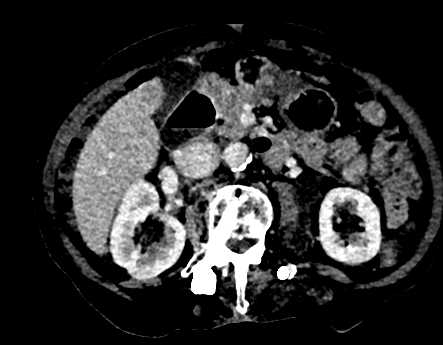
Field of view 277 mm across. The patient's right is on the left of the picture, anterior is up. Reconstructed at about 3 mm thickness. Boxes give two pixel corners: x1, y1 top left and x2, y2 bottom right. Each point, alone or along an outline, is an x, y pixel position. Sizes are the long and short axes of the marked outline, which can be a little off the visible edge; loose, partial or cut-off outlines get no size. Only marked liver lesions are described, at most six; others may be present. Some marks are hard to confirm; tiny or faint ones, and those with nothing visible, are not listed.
Portal venous CT of the liver, axial image, liver window, W 150 L 90.
There is a faintly hypoattenuating lesion in the liver, measuring about 11 x 9 mm. It measures about 90 HU against about 105 HU in the liver around it. Its bounding box is x1=145 y1=86 x2=159 y2=100.